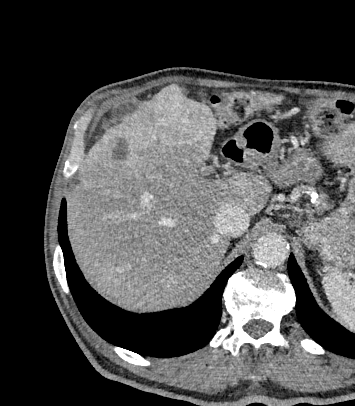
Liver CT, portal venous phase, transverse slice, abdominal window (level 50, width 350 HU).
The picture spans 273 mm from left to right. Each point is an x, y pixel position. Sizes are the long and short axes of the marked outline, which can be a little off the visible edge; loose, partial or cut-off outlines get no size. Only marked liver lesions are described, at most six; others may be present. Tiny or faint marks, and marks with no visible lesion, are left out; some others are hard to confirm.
This slice shows a poorly enhancing, hypoattenuating lesion in the right lobe, about 1.8 x 1.4 cm. It is hypoattenuating to the liver parenchyma by about 60 HU (35 versus 95 HU).